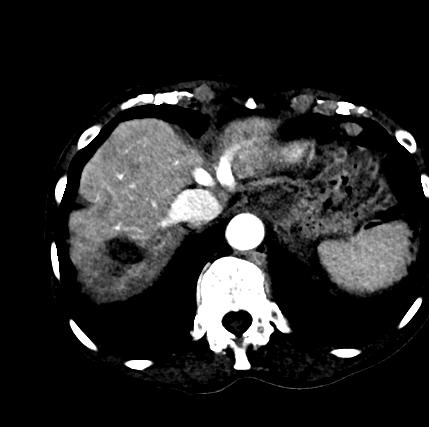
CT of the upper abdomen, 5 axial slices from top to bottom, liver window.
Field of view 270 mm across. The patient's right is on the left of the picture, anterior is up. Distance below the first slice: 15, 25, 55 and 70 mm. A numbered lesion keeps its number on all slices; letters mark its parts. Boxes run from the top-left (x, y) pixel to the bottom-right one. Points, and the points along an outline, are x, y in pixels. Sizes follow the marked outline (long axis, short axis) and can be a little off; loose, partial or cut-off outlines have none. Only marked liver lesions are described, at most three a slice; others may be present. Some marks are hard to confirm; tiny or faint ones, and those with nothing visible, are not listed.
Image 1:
(1) A rounded hypoattenuating lesion is seen in the right liver lobe; it measures about 2.7 x 2.5 cm on this slice. Its attenuation is about 50 HU; the adjacent liver is about 115 HU. It lies within (103, 236) to (145, 275).
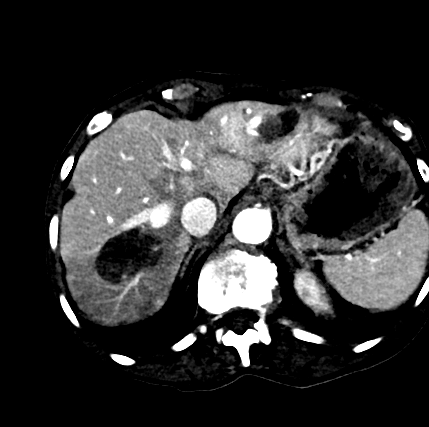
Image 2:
Two focal liver lesions are marked on this slice. (1) 4.4 x 2.8 cm ovoid hypoattenuating lesion in the right hepatic lobe, within (95, 228) to (161, 283). (2) Oval hypoattenuating lesion, 2.7 x 1.6 cm, in the left liver lobe, within (259, 110) to (297, 141). Lesion 1 measures about 50 HU against about 110 HU in the liver around it. It is well defined.
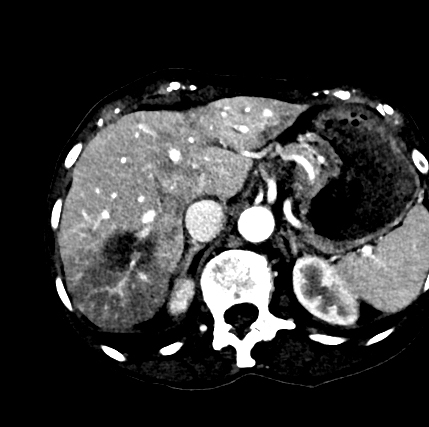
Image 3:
(1) Hypoattenuating mass in the right hepatic lobe, about 3.4 x 2.4 cm. It measures about 65 HU against about 125 HU in the liver around it. It is heterogeneous, ranging from about 45 to 110 HU. Position: (102, 232) to (154, 272).
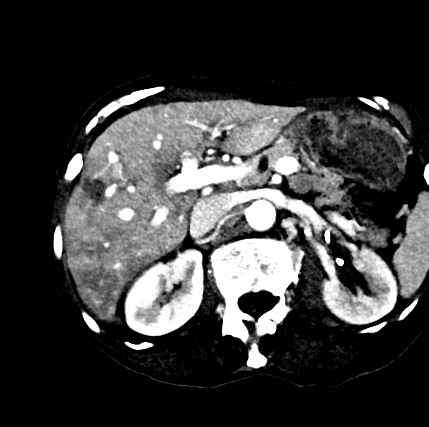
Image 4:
(3) There is a hypoattenuating focal lesion in the right hepatic lobe, measuring about 1.7 x 1.4 cm. Its attenuation is about 80 HU; the adjacent liver is about 130 HU. Location on the image: (82, 179) to (105, 202).
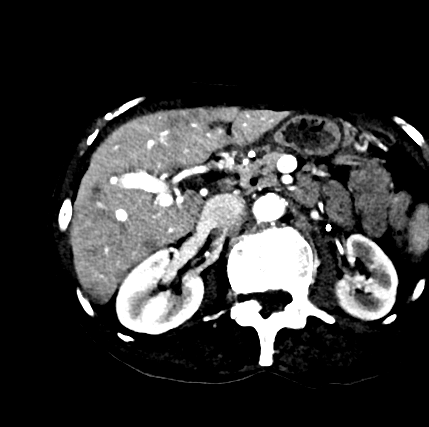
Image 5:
(3) Hypoattenuating lesion in the liver. It is larger on the slices above. Position: (96, 190).
Conclusion: These slices show three marked liver lesions in both lobes. The largest has a longest axial diameter of 44 mm over all slices, spans 38 mm from top to bottom and holds about 25 mL.